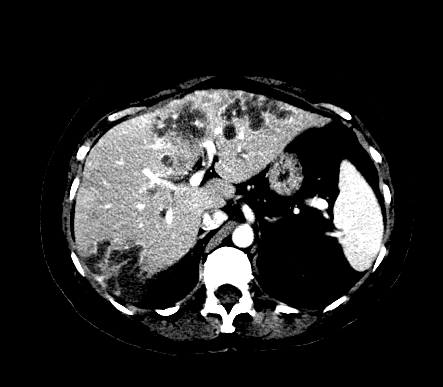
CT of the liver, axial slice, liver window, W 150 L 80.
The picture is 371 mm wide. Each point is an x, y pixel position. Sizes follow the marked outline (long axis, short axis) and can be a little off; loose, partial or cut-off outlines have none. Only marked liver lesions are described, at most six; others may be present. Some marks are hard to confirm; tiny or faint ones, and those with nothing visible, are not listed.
- Findings: This slice shows at least six marked areas, which belong to at least five liver lesions. (1) Hypoattenuating mass, 6.0 x 5.1 cm, in the right lobe, toward the back, at (117, 271). (2a) Large hypoattenuating part, in the left liver lobe, abutting the liver capsule, at (261, 112). (2b) Hypoattenuating part, 4.7 x 3.7 cm, mainly in the left lobe, at (187, 122). (3) Hypoattenuating lesion in the liver, at (167, 160). (4) Hypoattenuating lesion in the right liver lobe, at (151, 191). This slice passes near its lower end. (5) 0.5 cm hypoattenuating focal lesion in the right lobe, at (163, 213). At this size, lesion 5 is too small to characterize.
- Appearance: Lesion 1 measures about 30 HU against about 95 HU in the liver around it. It is heterogeneous, ranging from about 10 to 85 HU.
- Impression: Multiple liver lesions in both lobes. All are hypoattenuating to the liver.